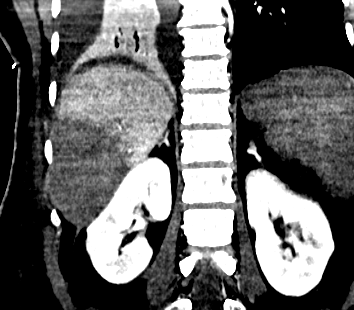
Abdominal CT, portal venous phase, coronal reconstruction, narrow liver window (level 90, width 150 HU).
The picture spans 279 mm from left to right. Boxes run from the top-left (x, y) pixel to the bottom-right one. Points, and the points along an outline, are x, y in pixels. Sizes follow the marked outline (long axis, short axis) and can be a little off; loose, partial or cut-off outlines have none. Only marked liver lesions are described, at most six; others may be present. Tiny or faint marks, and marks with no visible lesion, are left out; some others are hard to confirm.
- Findings: A large hypoattenuating mass lesion is seen in the right hepatic lobe.
- Appearance: Its attenuation is about 70 HU; the adjacent liver is about 115 HU.
- Position: (88, 165).
- Impression: Large hypoattenuating mass lesion in the right hepatic lobe.